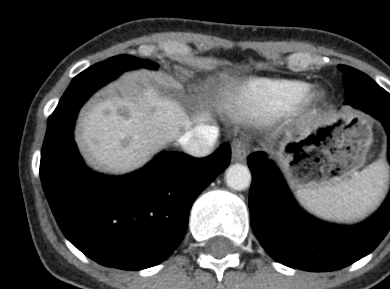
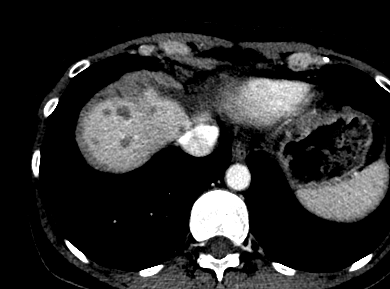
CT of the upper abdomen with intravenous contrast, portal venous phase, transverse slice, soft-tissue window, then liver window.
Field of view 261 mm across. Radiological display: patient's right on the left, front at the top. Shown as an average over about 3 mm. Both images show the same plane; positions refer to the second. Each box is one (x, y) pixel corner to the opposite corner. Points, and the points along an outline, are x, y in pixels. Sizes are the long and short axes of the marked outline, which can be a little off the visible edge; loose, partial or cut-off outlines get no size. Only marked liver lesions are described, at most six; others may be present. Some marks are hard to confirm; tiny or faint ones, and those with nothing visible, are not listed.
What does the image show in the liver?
Four marked liver lesions are seen on this slice. (1) Hypoattenuating lesion, 1.1 x 0.8 cm, in the right lobe, within (116, 106) to (130, 118). (2) 0.7 cm hypoattenuating lesion in the right liver lobe, within (121, 138) to (130, 146). (3) Hypoattenuating focal lesion, 0.5 cm, in the right hepatic lobe, within (103, 109) to (110, 115). (4) Hypoattenuating focal lesion, 0.3 cm, in the liver, within (151, 108) to (154, 111). At this size, lesions 3 and 4 are too small to characterize.
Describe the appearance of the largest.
Lesion 1's attenuation is about 70 HU; the adjacent liver is about 125 HU.